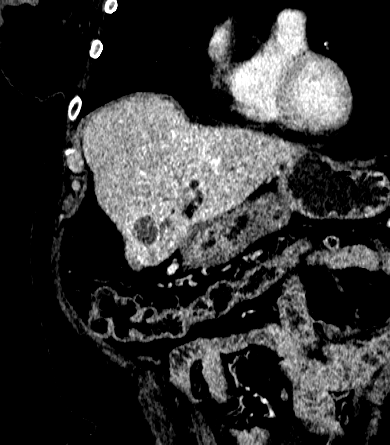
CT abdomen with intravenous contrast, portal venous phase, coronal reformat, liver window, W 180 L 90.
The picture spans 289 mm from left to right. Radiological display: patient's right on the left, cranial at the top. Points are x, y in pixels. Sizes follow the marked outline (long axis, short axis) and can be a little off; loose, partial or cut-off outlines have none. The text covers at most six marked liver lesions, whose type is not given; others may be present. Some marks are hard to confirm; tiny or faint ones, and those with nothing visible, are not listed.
Findings: This plane shows a hypoattenuating, poorly enhancing lesion in the right hepatic lobe, about 22 by 19 mm. It is hypoattenuating to the liver parenchyma by about 65 HU (55 versus 120 HU). Its margin is well defined.
Summary: Hypoattenuating, poorly enhancing lesion, 2.2 cm, in the right hepatic lobe.